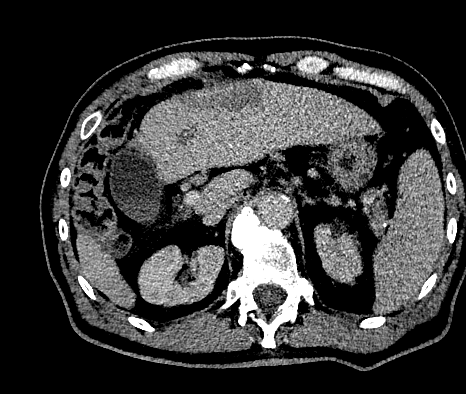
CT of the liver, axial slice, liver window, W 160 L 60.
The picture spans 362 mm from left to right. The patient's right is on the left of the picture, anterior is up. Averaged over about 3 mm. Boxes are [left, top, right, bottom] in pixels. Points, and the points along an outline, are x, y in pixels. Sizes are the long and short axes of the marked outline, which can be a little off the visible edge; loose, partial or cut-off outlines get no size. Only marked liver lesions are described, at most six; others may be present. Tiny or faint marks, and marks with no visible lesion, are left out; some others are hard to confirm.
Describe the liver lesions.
One marked liver lesion appears as two separate parts on this slice. (1a) Large hypoattenuating part, mostly in the left hepatic lobe, abutting the liver capsule, at (222, 93). This slice passes near its lower end. (1b) Oval hypoattenuating part, in the liver, at (186, 136). This slice passes near its lower end.
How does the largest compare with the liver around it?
Part 1a is hypoattenuating to the liver parenchyma by about 20 HU (50 versus 70 HU).